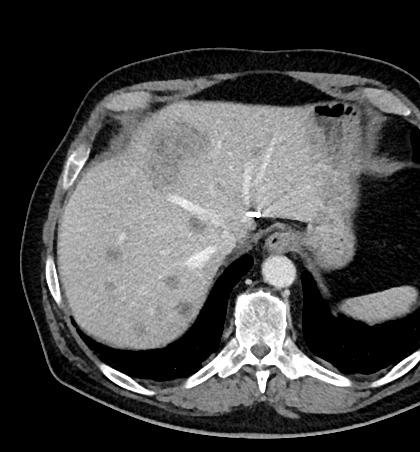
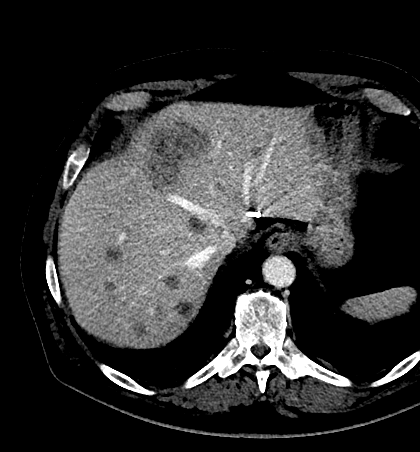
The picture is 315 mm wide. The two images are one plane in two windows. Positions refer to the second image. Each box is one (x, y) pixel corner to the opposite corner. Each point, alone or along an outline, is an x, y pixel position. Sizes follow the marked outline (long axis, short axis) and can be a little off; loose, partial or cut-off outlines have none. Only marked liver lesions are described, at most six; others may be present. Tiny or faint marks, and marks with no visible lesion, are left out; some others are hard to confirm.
CT abdomen with intravenous contrast, portal venous phase, transverse slice, shown in an abdominal window and a narrow liver window.
On this image: Seven marked liver lesions are seen on this slice. (1) Hypoattenuating mass in the liver, at (171, 145). (2) 15 by 12 mm hypoattenuating lesion in the liver, within (189, 216) to (206, 232). (3) 13 by 12 mm round hypoattenuating, poorly enhancing lesion in the right hepatic lobe, posteriorly, within (176, 301) to (193, 316). (4) Round hypoattenuating focal lesion, 13 by 12 mm, in the right lobe, within (105, 247) to (121, 261). (5) Hypoattenuating lesion, 12 by 10 mm, in the right lobe, within (164, 276) to (179, 288). (6) 10 by 8 mm rounded hypoattenuating focal lesion in the right lobe, posteriorly, within (133, 324) to (145, 335). Lesion 1's attenuation is about 75 HU; the adjacent liver is about 110 HU.
Conclusion: Multiple liver lesions. All are hypoattenuating to the liver.